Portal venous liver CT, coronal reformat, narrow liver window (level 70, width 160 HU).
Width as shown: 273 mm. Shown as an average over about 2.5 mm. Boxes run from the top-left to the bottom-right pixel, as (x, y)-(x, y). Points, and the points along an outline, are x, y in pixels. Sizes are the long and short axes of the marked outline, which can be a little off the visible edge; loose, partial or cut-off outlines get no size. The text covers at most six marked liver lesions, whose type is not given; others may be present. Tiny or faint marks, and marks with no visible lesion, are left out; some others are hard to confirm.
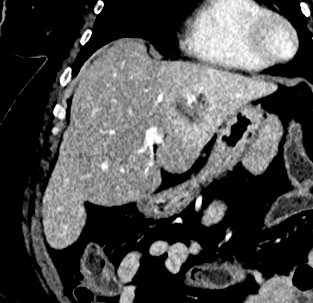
- Findings: A hypoattenuating lesion is seen in the left hepatic lobe.
- Appearance: Its attenuation is about 70 HU; the adjacent liver is about 105 HU. It shows heterogeneous contrast enhancement, from about 40 to 95 HU.
- Position: (193, 110).
- Impression: Hypoattenuating lesion in the left hepatic lobe on this plane.